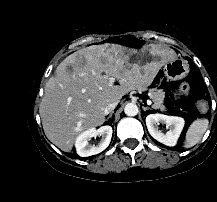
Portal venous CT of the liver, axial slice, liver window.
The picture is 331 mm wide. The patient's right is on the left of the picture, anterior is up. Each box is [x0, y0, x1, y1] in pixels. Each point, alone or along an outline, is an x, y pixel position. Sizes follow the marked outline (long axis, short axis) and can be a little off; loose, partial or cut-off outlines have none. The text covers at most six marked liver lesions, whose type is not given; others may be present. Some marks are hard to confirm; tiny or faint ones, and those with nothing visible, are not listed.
- Findings: There are at least five marked areas on this slice; they are parts of at least four liver lesions. (1a) Large hypoattenuating, poorly enhancing part, in the left liver lobe, at (142, 56). (2) Hypoattenuating lesion mostly in the right hepatic lobe, 3.7 x 1.9 cm overall, outline 78,54 79,55 82,55 84,57 85,59 85,64 82,66 76,66 74,68 74,70 72,72 72,73 71,74 68,74 66,71 66,66 69,64 74,64 76,61 76,56. (1b) Faintly hypoattenuating part, 1.5 x 1.2 cm, in the liver, within [100, 56, 108, 63]. (3) Hypoattenuating focal lesion, 0.9 x 0.7 cm, in the left hepatic lobe, within [140, 69, 144, 74]. (4) 0.6 cm hypoattenuating focal lesion in the liver, within [101, 72, 104, 74]. Lesions 3 and 4 are too small to characterize.
- Appearance: Part 1a's attenuation is about 60 HU; the adjacent liver is about 95 HU. Its outline is notched, as when neighboring lesions touch.
- Impression: Multiple liver lesions in both lobes. All are hypoattenuating to the liver.